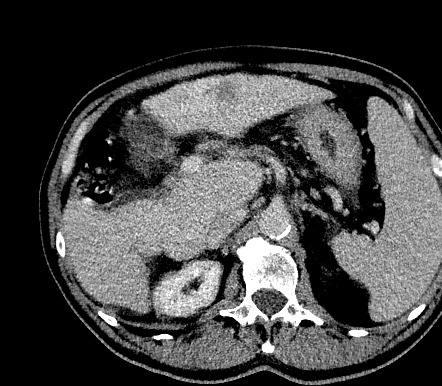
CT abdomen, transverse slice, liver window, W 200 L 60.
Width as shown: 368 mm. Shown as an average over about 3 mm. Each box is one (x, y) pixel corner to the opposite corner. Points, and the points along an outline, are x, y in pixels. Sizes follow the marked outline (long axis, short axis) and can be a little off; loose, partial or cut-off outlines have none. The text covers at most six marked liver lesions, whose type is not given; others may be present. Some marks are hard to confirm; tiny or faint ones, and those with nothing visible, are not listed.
On this image: There is a round hypoattenuating lesion in the left hepatic lobe. It is larger on the slices above. It measures about 60 HU against about 90 HU in the liver around it. Location on the image: (225, 90).
IMPRESSION: Round hypoattenuating lesion in the left hepatic lobe on this slice.